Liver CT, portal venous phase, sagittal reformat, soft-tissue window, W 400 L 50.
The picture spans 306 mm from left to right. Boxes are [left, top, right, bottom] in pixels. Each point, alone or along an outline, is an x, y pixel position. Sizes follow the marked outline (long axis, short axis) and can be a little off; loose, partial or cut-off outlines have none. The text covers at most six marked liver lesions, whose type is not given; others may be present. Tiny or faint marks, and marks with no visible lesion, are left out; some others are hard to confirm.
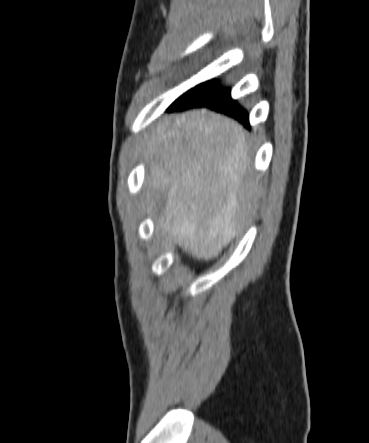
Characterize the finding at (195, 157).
Large lesion in the right lobe.
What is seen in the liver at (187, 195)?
Mass lesion in the right lobe.